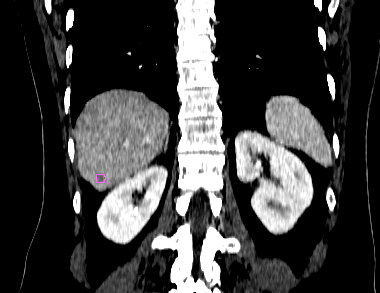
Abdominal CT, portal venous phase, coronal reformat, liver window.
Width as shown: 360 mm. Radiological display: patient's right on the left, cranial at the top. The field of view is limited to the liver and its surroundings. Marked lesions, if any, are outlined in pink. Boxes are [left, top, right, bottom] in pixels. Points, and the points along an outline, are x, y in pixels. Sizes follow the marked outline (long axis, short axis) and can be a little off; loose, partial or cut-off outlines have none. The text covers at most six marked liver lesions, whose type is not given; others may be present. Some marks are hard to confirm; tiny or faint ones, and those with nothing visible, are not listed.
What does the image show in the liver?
Hypoattenuating lesion in the right lobe, about 8 mm. At this size it is too small to characterize.